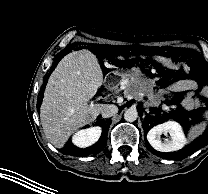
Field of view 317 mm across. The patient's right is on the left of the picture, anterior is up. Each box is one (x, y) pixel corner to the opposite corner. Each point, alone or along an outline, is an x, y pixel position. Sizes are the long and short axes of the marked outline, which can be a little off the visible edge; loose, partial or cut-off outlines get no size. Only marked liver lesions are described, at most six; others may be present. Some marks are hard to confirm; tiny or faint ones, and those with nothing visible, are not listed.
CT abdomen with intravenous contrast, portal venous phase, transverse slice, liver window.
- Findings: An oval hypoattenuating lesion is seen in the right lobe. It is larger on the slices above.
- Appearance: Its attenuation is about 75 HU; the adjacent liver is about 95 HU.
- Position: It lies at (89, 117).
- Impression: Oval hypoattenuating lesion in the right lobe.